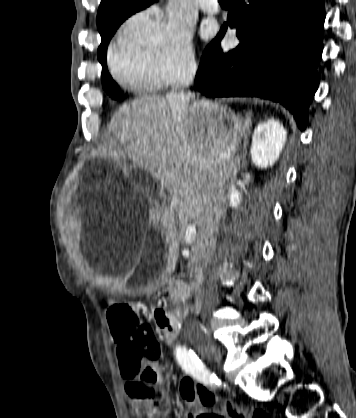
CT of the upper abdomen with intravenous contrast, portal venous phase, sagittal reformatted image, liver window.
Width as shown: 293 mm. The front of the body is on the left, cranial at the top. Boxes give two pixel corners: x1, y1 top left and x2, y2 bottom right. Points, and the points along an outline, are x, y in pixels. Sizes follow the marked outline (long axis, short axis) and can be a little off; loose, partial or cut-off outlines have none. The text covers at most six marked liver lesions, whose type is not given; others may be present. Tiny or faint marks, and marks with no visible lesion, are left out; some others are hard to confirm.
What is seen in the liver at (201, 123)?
Mildly hypoattenuating mass in the liver. Only its margin lies in this plane. It measures about 85 HU against about 100 HU in the liver around it.
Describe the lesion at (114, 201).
Large hypoattenuating lesion in the liver. It measures about 30 HU against about 85 HU in the liver around it.